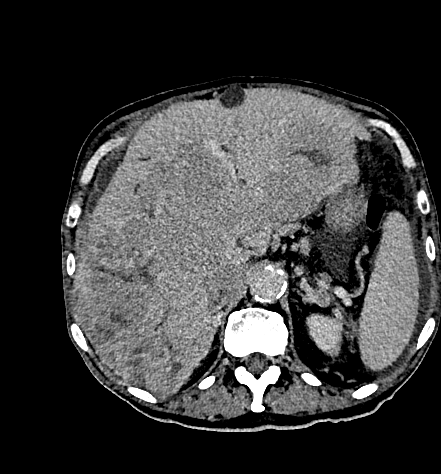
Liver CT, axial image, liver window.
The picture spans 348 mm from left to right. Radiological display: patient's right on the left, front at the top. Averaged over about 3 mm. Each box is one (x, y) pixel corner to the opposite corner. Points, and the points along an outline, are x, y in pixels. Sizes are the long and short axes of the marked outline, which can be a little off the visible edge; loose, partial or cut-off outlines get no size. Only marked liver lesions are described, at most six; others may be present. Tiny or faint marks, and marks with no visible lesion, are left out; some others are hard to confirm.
This slice shows at least four marked liver lesions. (1) Large lobulated heterogeneous mass lesion in the right lobe, at (121, 310). (2) Hypoattenuating lesion in the left liver lobe, at (237, 99). (3) Hypoattenuating focal lesion, in the left liver lobe, at (317, 158). (4) Hypoattenuating lesion in the right hepatic lobe, at (150, 211). This slice passes near its upper end. Lesion 1 may consist of adjoining lesions.